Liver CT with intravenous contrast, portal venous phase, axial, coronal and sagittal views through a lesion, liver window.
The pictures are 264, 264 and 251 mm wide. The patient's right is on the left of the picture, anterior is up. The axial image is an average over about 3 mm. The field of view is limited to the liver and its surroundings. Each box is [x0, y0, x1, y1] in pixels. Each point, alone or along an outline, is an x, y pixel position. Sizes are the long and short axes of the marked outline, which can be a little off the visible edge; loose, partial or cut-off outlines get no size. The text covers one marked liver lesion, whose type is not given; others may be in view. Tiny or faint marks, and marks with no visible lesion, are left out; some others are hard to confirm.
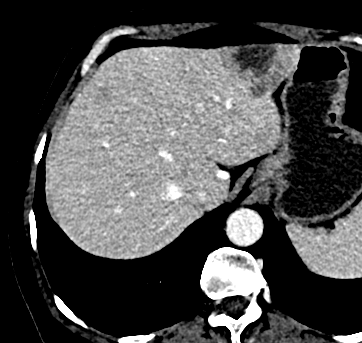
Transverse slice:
This slice shows a round hypoattenuating lesion in the left lobe, subcapsular, about 4.1 x 3.4 cm. Its attenuation is about 55 HU; the adjacent liver is about 100 HU. It is partially enhancing, ranging from about 20 to 90 HU. Its edge follows 252,44 275,45 281,63 281,72 276,84 260,96 254,96 250,90 250,83 234,74 228,65 230,54 234,48 242,45.
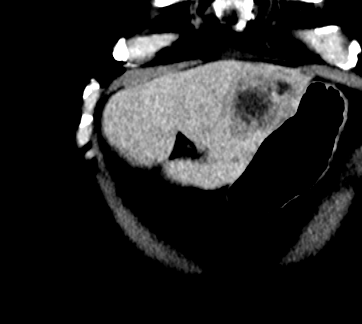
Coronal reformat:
5.6 x 4.3 cm. Outline: 242,70 256,71 257,73 261,73 266,77 272,79 282,79 290,85 292,92 291,95 280,95 277,97 280,104 277,117 268,128 253,130 252,132 239,137 232,135 232,122 229,115 228,104 238,74.
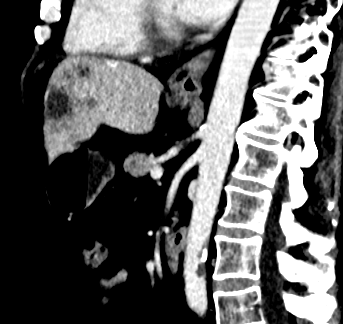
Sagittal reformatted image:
It lies at (63, 103).
Conclusion: Round hypoattenuating lesion in the left lobe.